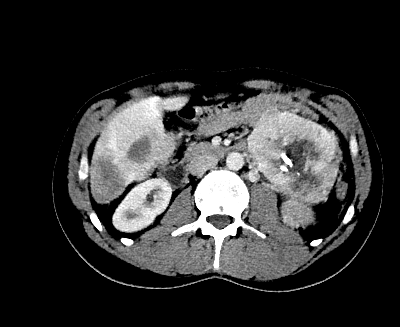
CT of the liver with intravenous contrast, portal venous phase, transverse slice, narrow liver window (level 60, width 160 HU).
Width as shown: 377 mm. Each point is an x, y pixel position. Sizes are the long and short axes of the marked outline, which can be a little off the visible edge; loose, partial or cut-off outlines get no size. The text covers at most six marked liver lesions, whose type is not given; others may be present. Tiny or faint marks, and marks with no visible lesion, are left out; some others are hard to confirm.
{"findings": "This slice shows two marked liver lesions. (1) Hypoattenuating, poorly enhancing lesion, in the right lobe, at (108, 178). (2) Hypoattenuating, poorly enhancing lesion, in the right liver lobe, at (139, 152).", "appearance": "Lesion 1 measures about 60 HU against about 95 HU in the liver around it.", "impression": "Two liver lesions in the right lobe on this slice."}